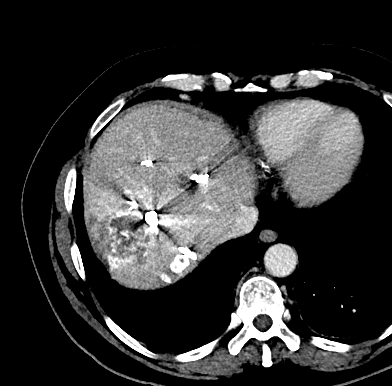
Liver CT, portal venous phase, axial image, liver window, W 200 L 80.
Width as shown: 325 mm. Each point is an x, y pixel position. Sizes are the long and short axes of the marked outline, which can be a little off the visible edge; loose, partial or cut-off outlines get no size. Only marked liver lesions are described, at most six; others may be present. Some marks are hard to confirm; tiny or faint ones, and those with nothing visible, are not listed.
On this image: At least two marked liver lesions are seen on this slice. (1) Large heterogeneous mass lesion in the right liver lobe, abutting the liver capsule, at (143, 248). (2) Hypoattenuating lesion, in the liver, at (182, 181). It is larger on the slices below. Lesion 1 contains markedly hyperattenuating material (over 1000 HU).
Impression: Multiple liver lesions.